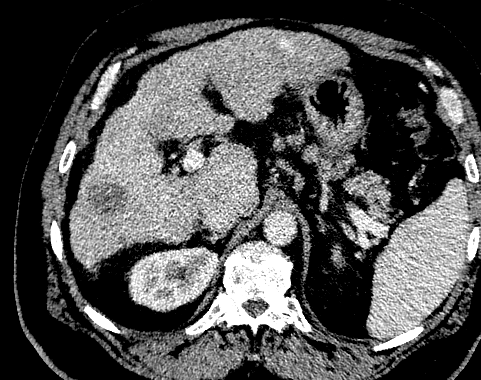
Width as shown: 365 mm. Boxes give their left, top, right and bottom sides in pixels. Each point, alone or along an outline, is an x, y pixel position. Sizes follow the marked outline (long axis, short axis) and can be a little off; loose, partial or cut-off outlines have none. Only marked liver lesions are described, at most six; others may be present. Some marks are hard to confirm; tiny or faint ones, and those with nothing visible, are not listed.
CT of the upper abdomen with intravenous contrast, portal venous phase, transverse slice, liver window.
Description: This slice shows a poorly enhancing, hypoattenuating lesion in the right hepatic lobe, about 32 by 26 mm. It is hypoattenuating to the liver parenchyma by about 30 HU (45 versus 75 HU). Outline: (99, 182) (116, 183) (124, 189) (126, 194) (126, 201) (124, 206) (120, 210) (114, 213) (99, 213) (92, 208) (87, 199) (86, 189) (90, 185).
Summary: Poorly enhancing, hypoattenuating lesion in the right hepatic lobe, up to 3.2 cm here.